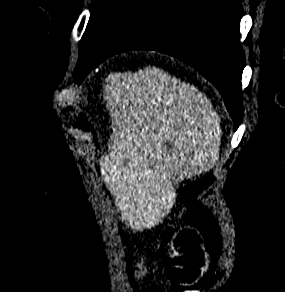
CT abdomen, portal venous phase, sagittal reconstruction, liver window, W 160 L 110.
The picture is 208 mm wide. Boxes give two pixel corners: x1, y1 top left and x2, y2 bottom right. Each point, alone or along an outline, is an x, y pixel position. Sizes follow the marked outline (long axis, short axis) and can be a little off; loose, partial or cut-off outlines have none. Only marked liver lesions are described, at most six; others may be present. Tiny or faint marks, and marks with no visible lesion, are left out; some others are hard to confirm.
Findings: Two focal liver lesions are marked on this plane. (1) 9 mm hypoattenuating lesion in the right hepatic lobe, outline 164,141 171,141 173,144 171,150 163,150 162,147. (2) Hypoattenuating focal lesion in the right hepatic lobe, at (150, 165). This plane passes near its edge.
Summary: Multiple liver lesions in the right lobe, up to 9 mm here.